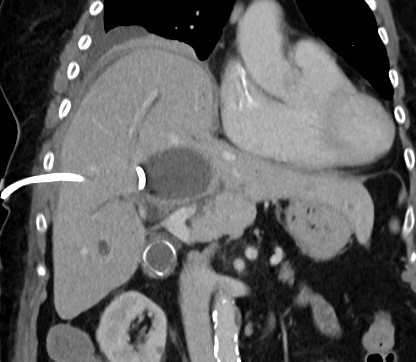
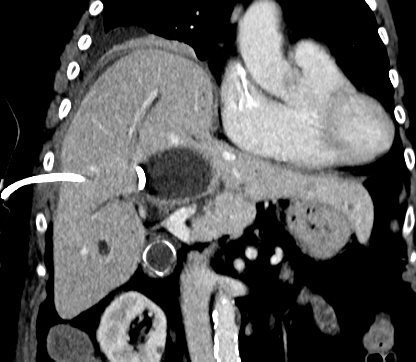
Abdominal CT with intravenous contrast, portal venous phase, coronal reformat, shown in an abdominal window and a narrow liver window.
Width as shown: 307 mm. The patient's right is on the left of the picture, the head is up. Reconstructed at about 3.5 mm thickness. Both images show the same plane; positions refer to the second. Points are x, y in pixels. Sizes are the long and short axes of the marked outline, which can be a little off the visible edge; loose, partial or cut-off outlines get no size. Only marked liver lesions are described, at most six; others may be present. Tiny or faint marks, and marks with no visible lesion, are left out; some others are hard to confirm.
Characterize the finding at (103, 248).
Ovoid hypoattenuating focal lesion in the right lobe, about 1.2 x 0.9 cm. It measures about 15 HU against about 85 HU in the liver around it. Its margin is well defined.
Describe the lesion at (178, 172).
Hypoattenuating lesion in the liver, about 5.4 x 3.7 cm. It is hypoattenuating to the liver parenchyma by about 65 HU (20 versus 85 HU). A markedly hyperattenuating focus of over 1000 HU lies within it.